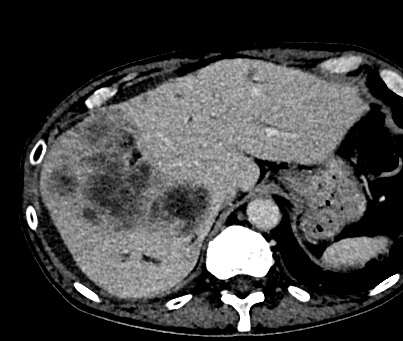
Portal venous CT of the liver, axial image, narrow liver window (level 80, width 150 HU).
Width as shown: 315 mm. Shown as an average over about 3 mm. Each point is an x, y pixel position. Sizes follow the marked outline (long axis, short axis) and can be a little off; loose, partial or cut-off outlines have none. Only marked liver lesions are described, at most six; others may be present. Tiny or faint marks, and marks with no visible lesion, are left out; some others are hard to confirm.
{"findings": "One marked liver lesion appears as three separate parts on this slice. (1a) Large lobulated hypoattenuating, poorly enhancing part, in the right lobe, at (117, 189). (1b) 49 by 40 mm poorly enhancing, hypoattenuating part mainly in the right lobe, at (185, 205). (1c) 23 by 21 mm rounded hypoattenuating part in the right liver lobe, at (62, 182).", "appearance": "Part 1a is hypoattenuating to the liver parenchyma by about 30 HU (50 versus 80 HU). It could be a cluster of lesions or two adjacent lesions that have merged."}